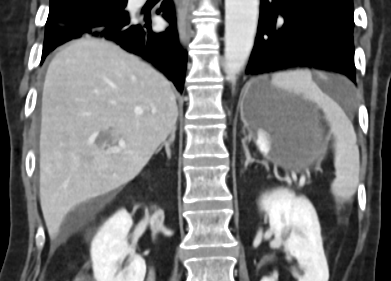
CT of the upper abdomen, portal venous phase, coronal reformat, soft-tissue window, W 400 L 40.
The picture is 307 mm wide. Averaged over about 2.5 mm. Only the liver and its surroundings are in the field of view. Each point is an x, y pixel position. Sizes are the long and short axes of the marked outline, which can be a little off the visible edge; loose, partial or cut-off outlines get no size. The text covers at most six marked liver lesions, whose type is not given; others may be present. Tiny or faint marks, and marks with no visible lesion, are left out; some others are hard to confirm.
Findings: Poorly enhancing, hypoattenuating lesion in the right liver lobe. Its attenuation is about 60 HU; the adjacent liver is about 120 HU. Position: (105, 137).
IMPRESSION: Poorly enhancing, hypoattenuating lesion in the right liver lobe on this plane.